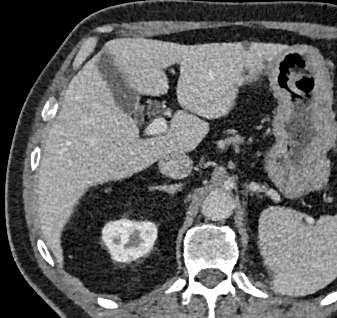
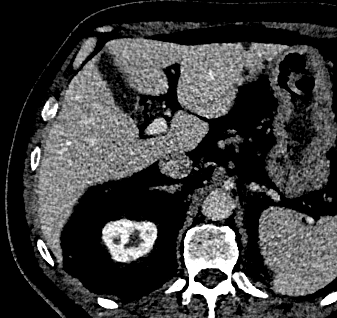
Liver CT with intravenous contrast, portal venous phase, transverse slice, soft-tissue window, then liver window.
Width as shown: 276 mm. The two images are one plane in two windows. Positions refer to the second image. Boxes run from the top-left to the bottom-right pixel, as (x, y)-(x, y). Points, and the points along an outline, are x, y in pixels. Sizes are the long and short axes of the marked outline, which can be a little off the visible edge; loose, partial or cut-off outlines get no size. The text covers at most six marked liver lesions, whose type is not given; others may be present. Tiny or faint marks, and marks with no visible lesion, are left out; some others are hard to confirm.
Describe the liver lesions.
Two focal liver lesions are marked on this slice. (1) Hypoattenuating lesion, 8 mm, in the left lobe, outline (243, 67) (246, 67) (249, 70) (249, 74) (246, 76) (243, 76) (241, 73). (2) 6 mm hypoattenuating lesion in the left lobe, subcapsular, outline (245, 43) (248, 44) (247, 49) (245, 49) (243, 46) (243, 44). At this size, lesion 1 is too small to characterize.